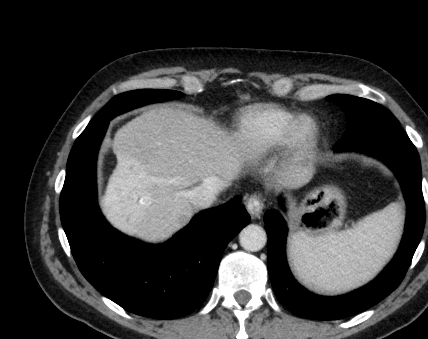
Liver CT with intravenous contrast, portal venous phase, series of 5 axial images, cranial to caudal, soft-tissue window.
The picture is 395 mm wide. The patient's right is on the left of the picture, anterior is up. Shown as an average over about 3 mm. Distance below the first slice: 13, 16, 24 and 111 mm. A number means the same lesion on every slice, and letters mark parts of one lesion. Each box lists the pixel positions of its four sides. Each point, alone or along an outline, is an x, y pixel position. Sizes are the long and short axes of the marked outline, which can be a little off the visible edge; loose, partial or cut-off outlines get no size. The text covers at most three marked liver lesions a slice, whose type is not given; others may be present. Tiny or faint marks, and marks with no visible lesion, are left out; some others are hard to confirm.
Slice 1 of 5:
(1) A hypoattenuating focal lesion is seen in the right hepatic lobe, posteriorly, subcapsular. It is larger on the slices below. It lies at (183, 220).
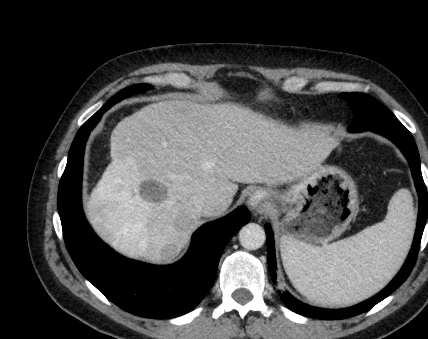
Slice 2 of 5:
Three marked liver lesions are seen on this slice. (2) Ovoid hypoattenuating lesion, 2.7 x 2.1 cm, in the right lobe, within left=139, top=180, right=167, bottom=202. (1) 2.0 x 1.6 cm hypoattenuating lesion in the right hepatic lobe, toward the back, within left=173, top=215, right=193, bottom=231. (3) Rounded hypoattenuating lesion, 1.6 x 1.5 cm, in the right lobe, toward the back, within left=161, top=242, right=177, bottom=257. Lesion 2 measures about 40 HU against about 125 HU in the liver around it. It is well circumscribed.
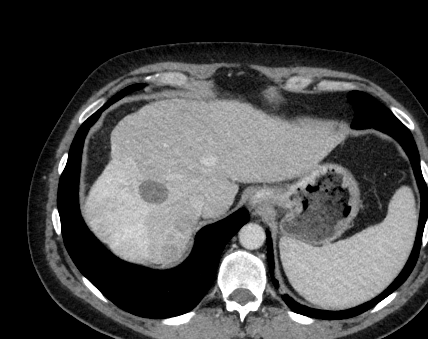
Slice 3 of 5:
Three marked liver lesions are seen on this slice. (2) 2.8 x 2.1 cm ovoid poorly enhancing, hypoattenuating lesion in the right lobe, within left=139, top=180, right=167, bottom=203. (1) 1.9 x 1.5 cm hypoattenuating lesion in the right hepatic lobe, toward the back, within left=174, top=215, right=193, bottom=231. (3) Hypoattenuating focal lesion in the right lobe, posteriorly, at (169, 249). Lesion 2 is hypoattenuating to the liver parenchyma by about 80 HU (45 versus 125 HU). It is well circumscribed.
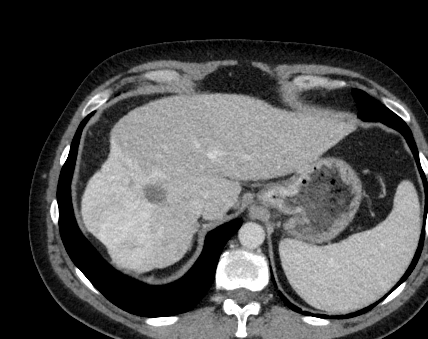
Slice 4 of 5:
(2) This slice shows a hypoattenuating, poorly enhancing lesion in the right lobe, about 2.2 x 1.8 cm. It measures about 45 HU against about 125 HU in the liver around it. It lies within left=144, top=184, right=166, bottom=203.
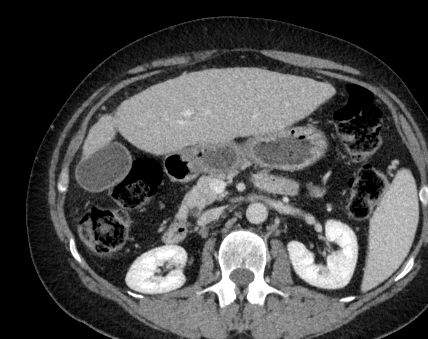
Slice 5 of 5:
No focal liver lesion is marked on this slice.
IMPRESSION: Three marked liver lesions are seen on these slices in the right lobe. The largest is 2.7 x 2.3 x 2.9 cm in extent (transverse x anteroposterior x craniocaudal), about 8.9 mL.